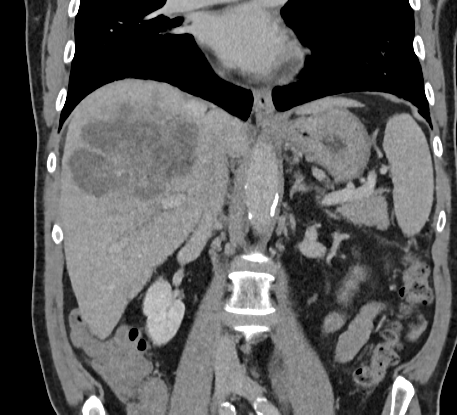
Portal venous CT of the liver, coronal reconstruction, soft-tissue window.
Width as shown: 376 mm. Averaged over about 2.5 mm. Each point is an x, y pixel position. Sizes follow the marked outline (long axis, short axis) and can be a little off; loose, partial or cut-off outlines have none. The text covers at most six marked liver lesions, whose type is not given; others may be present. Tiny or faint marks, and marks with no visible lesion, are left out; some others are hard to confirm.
On this image: Hypoattenuating, poorly enhancing mass lesion in the right liver lobe, about 111 x 81 mm. It measures about 40 HU against about 85 HU in the liver around it.
Summary: Hypoattenuating, poorly enhancing mass lesion in the right liver lobe, up to 11.1 cm here.